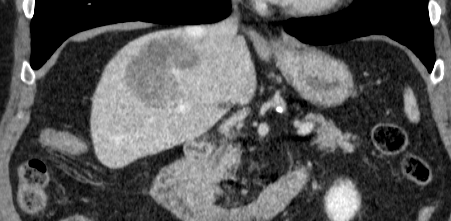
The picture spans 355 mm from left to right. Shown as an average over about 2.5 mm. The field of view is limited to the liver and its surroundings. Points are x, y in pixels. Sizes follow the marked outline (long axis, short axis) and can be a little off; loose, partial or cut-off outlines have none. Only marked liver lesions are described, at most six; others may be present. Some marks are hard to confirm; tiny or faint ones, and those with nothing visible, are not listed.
Portal venous abdominal CT, coronal reformatted image, soft-tissue window, W 400 L 50.
Findings: A hypoattenuating lesion is seen in the liver; it measures about 61 x 50 mm on this plane. It measures about 65 HU against about 130 HU in the liver around it. It enhances unevenly, from about 40 to 100 HU. It is well circumscribed.
Impression: Hypoattenuating lesion in the liver, 6.1 cm on this plane.